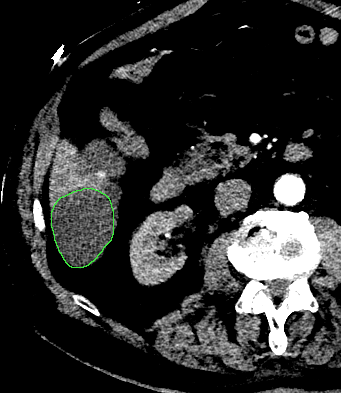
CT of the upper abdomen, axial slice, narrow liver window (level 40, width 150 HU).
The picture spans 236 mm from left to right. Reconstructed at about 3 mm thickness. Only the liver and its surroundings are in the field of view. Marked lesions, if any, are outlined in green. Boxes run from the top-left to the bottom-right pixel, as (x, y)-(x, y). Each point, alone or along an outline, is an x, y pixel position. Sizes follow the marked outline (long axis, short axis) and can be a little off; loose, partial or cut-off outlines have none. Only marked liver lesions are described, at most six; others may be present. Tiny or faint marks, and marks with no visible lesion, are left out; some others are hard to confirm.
On this image: This slice shows a hypoattenuating lesion in the right hepatic lobe, about 55 by 43 mm. It is hypoattenuating to the liver parenchyma by about 35 HU (15 versus 50 HU).
Impression: Hypoattenuating lesion in the right hepatic lobe, up to 5.5 cm here.